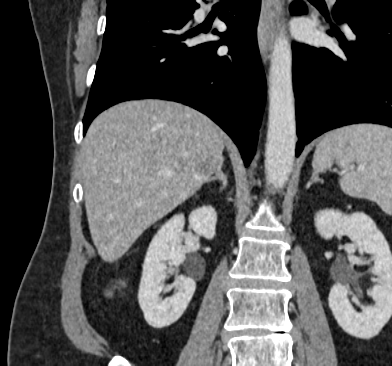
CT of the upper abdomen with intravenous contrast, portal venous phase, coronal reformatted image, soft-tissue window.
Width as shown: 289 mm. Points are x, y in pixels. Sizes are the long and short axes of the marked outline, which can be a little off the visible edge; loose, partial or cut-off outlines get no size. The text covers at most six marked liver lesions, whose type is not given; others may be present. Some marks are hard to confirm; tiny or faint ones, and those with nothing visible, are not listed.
On this image: There is a hypoattenuating, poorly enhancing lesion in the right lobe, measuring about 15 x 13 mm. It measures about 60 HU against about 90 HU in the liver around it. Position: (201, 165).
Summary: Hypoattenuating, poorly enhancing lesion, 1.5 cm, in the right lobe.